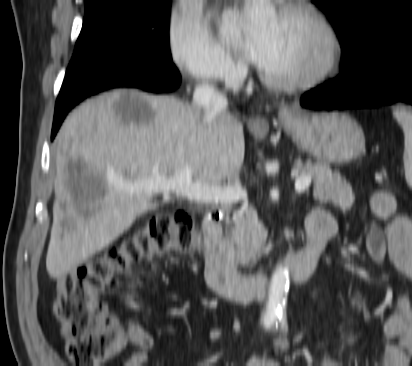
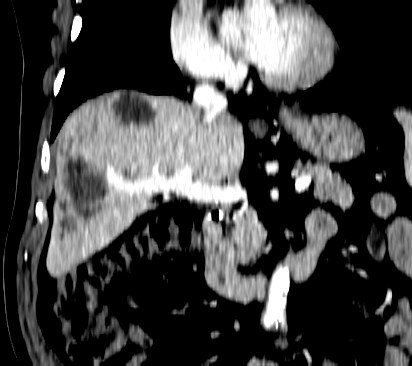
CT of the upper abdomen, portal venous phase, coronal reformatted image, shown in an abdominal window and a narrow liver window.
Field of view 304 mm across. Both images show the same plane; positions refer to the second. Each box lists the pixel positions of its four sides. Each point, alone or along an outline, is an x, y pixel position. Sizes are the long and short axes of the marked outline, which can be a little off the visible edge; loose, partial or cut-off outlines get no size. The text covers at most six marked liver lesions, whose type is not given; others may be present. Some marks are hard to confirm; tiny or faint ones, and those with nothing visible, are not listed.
Findings: Two marked liver lesions are seen on this plane. (1) Large hypoattenuating mass in the right lobe, at (86, 192). (2) Hypoattenuating lesion, 31 by 24 mm, in the right hepatic lobe, subcapsular, outline (123, 91) (131, 91) (132, 95) (142, 95) (144, 101) (148, 102) (149, 107) (152, 108) (153, 112) (152, 121) (150, 121) (149, 124) (121, 124) (121, 122) (118, 121) (113, 105) (114, 102) (117, 101) (119, 95) (123, 94). Lesion 1's attenuation is about 45 HU; the adjacent liver is about 95 HU. It is partially enhancing, ranging from about 20 to 80 HU.
IMPRESSION: Multiple liver lesions in the right lobe.